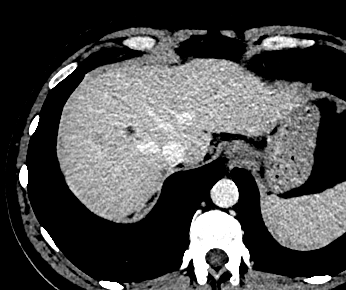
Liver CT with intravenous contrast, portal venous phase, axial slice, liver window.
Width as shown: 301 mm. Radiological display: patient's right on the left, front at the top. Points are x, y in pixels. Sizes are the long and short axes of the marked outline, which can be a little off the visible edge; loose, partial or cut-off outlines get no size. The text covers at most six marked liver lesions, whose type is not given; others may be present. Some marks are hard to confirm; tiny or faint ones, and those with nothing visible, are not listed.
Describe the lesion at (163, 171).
Hypoattenuating focal lesion in the right lobe, about 4 mm. At this size it is too small to characterize.
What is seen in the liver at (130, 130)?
Hypoattenuating lesion in the right hepatic lobe. It is larger on the slices below.